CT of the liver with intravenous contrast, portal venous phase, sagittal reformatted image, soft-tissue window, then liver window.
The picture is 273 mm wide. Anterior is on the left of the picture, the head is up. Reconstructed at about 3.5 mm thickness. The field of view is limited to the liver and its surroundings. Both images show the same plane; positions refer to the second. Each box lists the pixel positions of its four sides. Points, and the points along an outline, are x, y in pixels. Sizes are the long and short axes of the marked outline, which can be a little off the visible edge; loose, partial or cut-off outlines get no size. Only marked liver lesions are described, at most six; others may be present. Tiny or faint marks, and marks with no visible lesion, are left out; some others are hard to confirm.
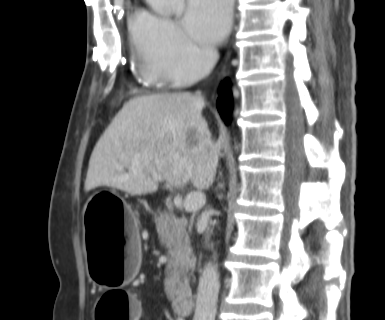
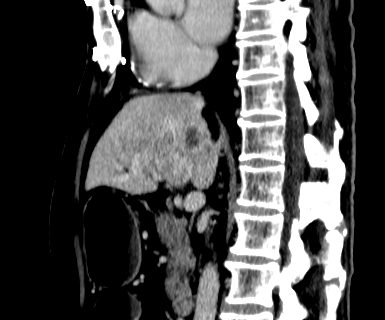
This plane shows at least two marked liver lesions. (1) Mildly hypoattenuating lesion mostly in the left hepatic lobe, at (146, 136). This plane passes near its edge. (2) 16 x 11 mm poorly enhancing, hypoattenuating lesion in the liver, within left=185, top=127, right=200, bottom=149. Lesion 1's attenuation is about 100 HU; the adjacent liver is about 110 HU.